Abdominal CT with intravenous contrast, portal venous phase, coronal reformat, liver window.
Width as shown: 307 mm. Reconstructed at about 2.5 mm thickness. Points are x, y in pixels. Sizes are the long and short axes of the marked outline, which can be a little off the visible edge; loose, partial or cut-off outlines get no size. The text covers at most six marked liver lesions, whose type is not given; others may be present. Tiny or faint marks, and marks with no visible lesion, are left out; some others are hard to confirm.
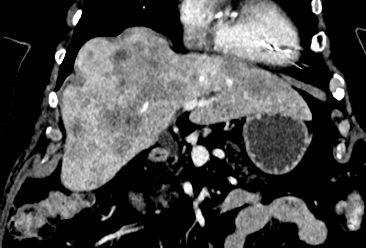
On this image: There are at least five marked areas on this plane; they are parts of at least four liver lesions. (1a) Large hypoattenuating part, in the liver, at (124, 122). (2) Ovoid hypoattenuating, poorly enhancing lesion, 1.5 x 1.1 cm, in the liver, at (121, 55). (3) Round hypoattenuating lesion, 1.4 x 1.3 cm, in the right lobe, at (76, 127). (1b) 0.9 cm hypoattenuating part in the liver, at (121, 83). (4) Hypoattenuating lesion in the left hepatic lobe, at (194, 77). This plane passes near its edge. Part 1a is hypoattenuating to the liver parenchyma by about 20 HU (75 versus 95 HU). It may consist of adjoining lesions.
Summary: Multiple liver lesions in both lobes. All are hypoattenuating to the liver.